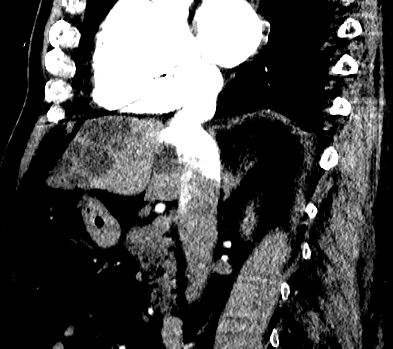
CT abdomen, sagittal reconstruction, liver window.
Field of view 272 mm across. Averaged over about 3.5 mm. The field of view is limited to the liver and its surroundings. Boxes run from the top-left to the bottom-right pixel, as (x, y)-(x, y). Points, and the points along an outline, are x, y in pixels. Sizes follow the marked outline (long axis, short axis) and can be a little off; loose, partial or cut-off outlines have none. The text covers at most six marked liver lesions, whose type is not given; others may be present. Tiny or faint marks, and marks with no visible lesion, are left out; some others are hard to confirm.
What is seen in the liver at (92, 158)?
Lobulated hypoattenuating lesion mainly in the left lobe, about 6.8 x 3.3 cm overall. It measures about 10 HU against about 50 HU in the liver around it. It could be a cluster of lesions or two adjacent lesions that have merged.
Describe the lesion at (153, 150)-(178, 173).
Round hypoattenuating lesion in the liver, about 1.9 x 1.8 cm. Its attenuation is about 15 HU; the adjacent liver is about 55 HU.